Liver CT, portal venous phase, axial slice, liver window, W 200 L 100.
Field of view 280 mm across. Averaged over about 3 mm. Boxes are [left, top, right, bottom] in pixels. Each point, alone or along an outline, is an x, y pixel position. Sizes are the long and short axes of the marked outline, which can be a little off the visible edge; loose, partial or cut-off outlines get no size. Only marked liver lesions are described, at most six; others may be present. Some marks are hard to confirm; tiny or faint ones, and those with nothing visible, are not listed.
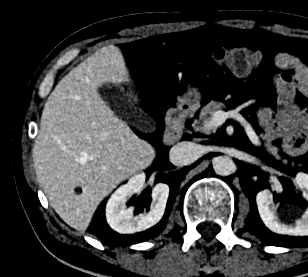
Hypoattenuating lesion in the right liver lobe, toward the back, about 0.8 cm. At this size it is too small to characterize. Its edge follows 78,186 81,188 81,192 79,194 74,192 74,188.